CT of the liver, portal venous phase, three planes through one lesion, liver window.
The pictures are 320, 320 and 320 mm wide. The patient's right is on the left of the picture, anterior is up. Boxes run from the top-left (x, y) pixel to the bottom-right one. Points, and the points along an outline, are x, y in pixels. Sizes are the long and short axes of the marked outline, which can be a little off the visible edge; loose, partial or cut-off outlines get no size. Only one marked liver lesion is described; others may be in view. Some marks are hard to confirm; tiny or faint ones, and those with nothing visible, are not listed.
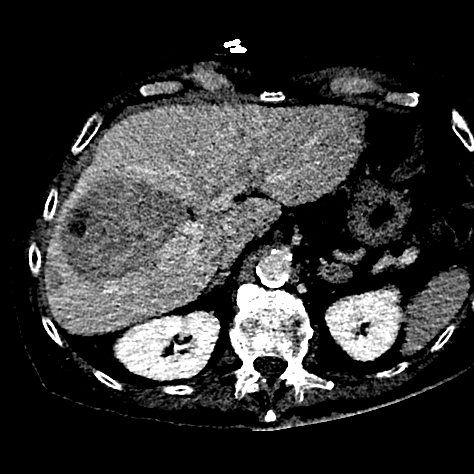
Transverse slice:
This slice shows a round hypoattenuating lesion in the right liver lobe, about 1.0 x 0.9 cm. Its attenuation is about 100 HU; the adjacent liver is about 120 HU. Location on the image: (49, 273) to (62, 288).
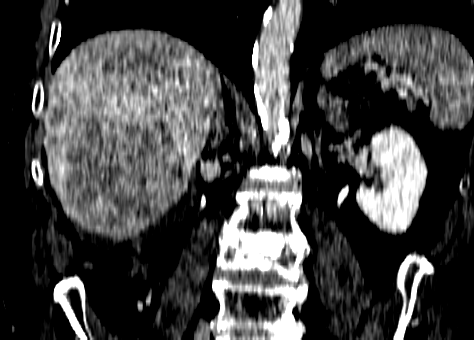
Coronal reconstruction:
1.6 x 1.2 cm. Position: (48, 104) to (65, 125).
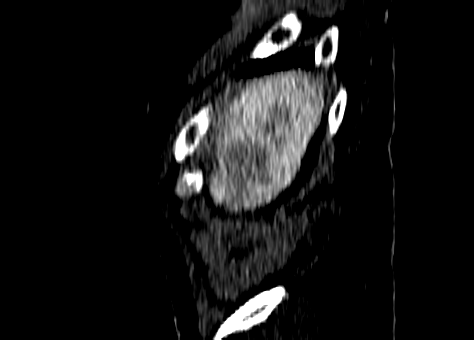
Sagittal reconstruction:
Location on the image: (280, 114).
Summary: Round hypoattenuating lesion in the right liver lobe.